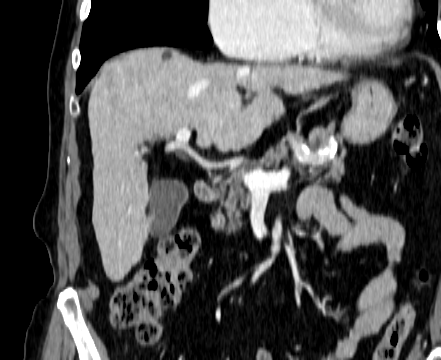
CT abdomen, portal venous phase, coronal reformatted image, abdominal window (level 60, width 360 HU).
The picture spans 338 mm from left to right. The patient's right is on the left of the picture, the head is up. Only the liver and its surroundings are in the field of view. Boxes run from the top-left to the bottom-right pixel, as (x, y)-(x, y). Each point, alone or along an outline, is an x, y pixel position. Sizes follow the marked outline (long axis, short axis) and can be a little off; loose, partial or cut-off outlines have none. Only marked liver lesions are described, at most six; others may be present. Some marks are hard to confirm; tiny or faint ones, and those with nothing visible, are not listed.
Findings: Hypoattenuating lesion in the right lobe, abutting the liver capsule, about 1.0 x 0.8 cm. Its attenuation is about 10 HU; the adjacent liver is about 125 HU. It is well defined. Outline: (164, 50) (169, 50) (171, 52) (170, 59) (167, 59) (166, 62) (164, 62) (161, 56).
IMPRESSION: Hypoattenuating lesion, 1.0 cm, in the right lobe.